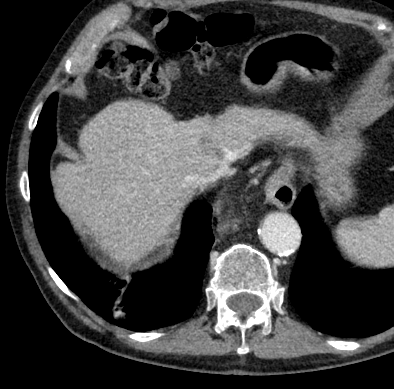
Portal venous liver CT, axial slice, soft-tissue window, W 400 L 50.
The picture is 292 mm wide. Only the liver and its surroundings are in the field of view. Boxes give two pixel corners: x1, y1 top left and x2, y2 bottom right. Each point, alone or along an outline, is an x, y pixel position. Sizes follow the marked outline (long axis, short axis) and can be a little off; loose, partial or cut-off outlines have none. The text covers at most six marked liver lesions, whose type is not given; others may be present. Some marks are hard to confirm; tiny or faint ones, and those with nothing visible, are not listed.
On this image: An oval hypoattenuating focal lesion is seen mainly in the left lobe. It is larger on the slices below. It is hypoattenuating to the liver parenchyma by about 35 HU (75 versus 110 HU). Position: (209, 146).
IMPRESSION: Oval hypoattenuating focal lesion mainly in the left lobe on this slice.